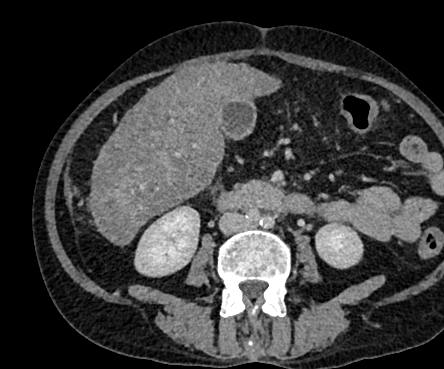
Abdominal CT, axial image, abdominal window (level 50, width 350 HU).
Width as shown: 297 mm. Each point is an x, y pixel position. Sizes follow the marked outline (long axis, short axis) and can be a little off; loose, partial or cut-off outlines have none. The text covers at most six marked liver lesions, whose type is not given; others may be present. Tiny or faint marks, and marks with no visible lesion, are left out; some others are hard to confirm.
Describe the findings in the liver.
There is a hypoattenuating lesion in the right lobe, subcapsular. It is larger on the slices above.
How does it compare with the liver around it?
It measures about 40 HU against about 60 HU in the liver around it.
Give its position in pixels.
It lies at (117, 227).